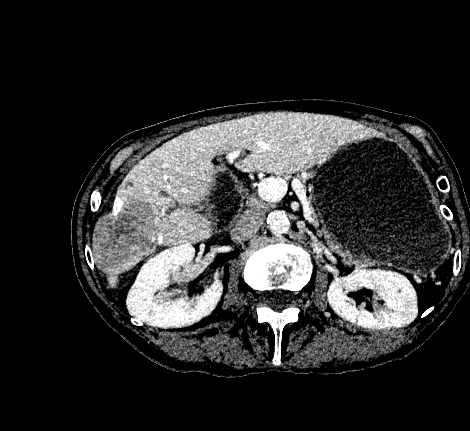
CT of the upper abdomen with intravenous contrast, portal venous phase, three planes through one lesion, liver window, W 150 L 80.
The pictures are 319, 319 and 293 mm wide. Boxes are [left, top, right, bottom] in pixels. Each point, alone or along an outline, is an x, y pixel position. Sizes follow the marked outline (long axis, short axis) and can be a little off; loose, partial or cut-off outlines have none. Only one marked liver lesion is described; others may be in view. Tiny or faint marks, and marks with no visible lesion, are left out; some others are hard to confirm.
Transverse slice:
An ovoid hypoattenuating lesion is seen in the right liver lobe; it measures about 5.0 x 3.6 cm on this slice. Its attenuation is about 80 HU; the adjacent liver is about 110 HU. Location on the image: [95, 198, 156, 262].
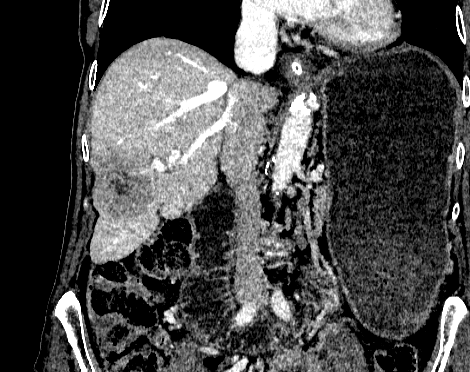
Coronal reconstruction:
5.2 x 4.1 cm. It lies within [95, 148, 156, 221].
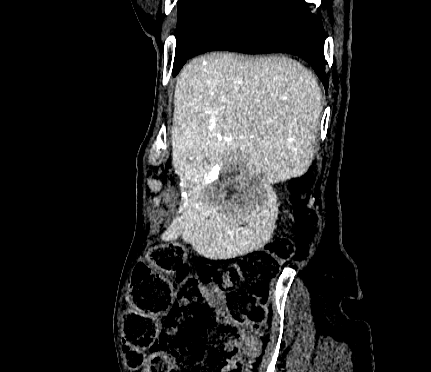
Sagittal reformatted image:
It lies at (233, 187).
Impression: Ovoid hypoattenuating lesion in the right liver lobe.